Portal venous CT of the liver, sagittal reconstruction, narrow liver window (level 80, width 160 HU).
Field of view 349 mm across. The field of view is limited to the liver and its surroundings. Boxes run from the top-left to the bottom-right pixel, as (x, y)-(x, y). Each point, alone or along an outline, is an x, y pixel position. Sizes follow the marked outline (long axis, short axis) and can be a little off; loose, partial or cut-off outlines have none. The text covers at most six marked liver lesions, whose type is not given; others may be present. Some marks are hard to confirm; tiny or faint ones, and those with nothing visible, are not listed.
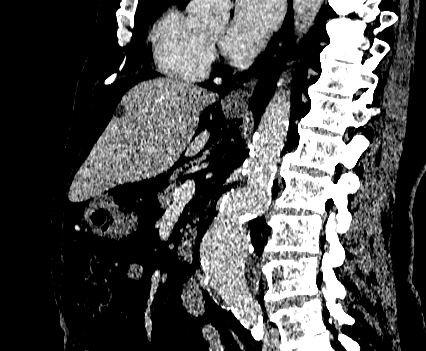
Findings: Hypoattenuating lesion in the left liver lobe, about 1.2 x 1.0 cm. Its attenuation is about 25 HU; the adjacent liver is about 85 HU. It is well circumscribed. Its outline runs through (119, 105) (122, 105) (124, 107) (124, 115) (120, 118) (114, 116) (115, 107).
Summary: Hypoattenuating lesion, 1.2 cm, in the left liver lobe.